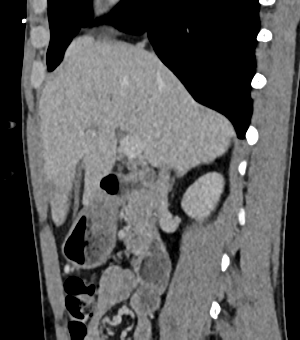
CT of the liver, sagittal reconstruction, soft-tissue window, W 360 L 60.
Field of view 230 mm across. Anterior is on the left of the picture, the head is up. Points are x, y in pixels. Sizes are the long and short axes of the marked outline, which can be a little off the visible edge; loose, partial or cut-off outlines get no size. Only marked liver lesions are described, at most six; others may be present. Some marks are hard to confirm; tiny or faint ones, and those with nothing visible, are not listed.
FINDINGS: There is an ovoid hypoattenuating focal lesion in the liver, measuring about 12 x 8 mm. Its attenuation is about 55 HU; the adjacent liver is about 80 HU. Location on the image: (52, 187).
Summary: Ovoid hypoattenuating focal lesion in the liver, up to 1.2 cm here.